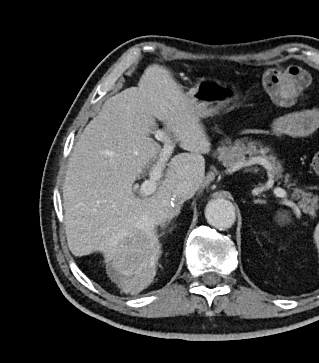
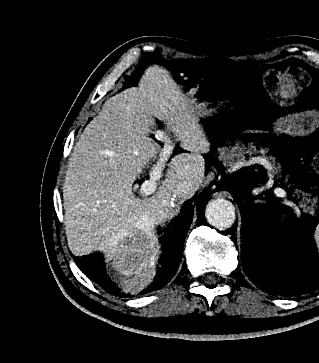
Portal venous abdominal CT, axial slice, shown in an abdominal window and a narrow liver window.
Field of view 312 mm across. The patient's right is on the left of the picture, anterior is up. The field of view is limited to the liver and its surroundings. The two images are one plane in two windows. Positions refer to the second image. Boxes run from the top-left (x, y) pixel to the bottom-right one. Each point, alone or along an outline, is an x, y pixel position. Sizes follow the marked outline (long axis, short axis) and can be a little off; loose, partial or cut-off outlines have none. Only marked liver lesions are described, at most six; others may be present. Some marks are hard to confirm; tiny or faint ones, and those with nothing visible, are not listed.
Description: Hypoattenuating mass in the right liver lobe, about 6.2 x 4.3 cm. It is hypoattenuating to the liver parenchyma by about 20 HU (85 versus 105 HU). Its outline runs through 133,228 143,229 148,233 151,239 152,242 152,258 150,261 152,264 152,271 149,279 141,287 137,289 128,289 118,282 113,280 110,277 108,272 108,268 110,262 114,259 114,246 118,238 125,231.
Summary: Hypoattenuating mass in the right liver lobe, up to 6.2 cm here.